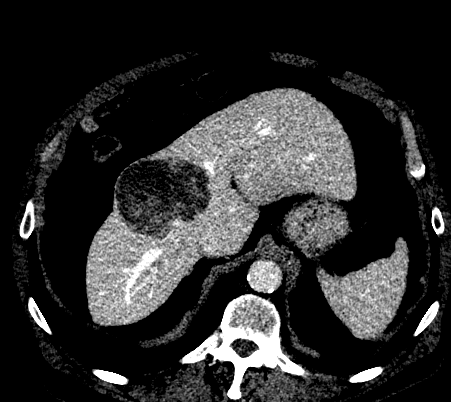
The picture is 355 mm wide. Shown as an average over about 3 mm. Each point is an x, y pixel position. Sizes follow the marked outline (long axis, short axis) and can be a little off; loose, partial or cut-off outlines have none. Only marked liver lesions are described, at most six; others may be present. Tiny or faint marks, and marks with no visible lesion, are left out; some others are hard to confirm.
CT of the liver, portal venous phase, transverse slice, liver window.
A hypoattenuating mass is seen in the liver, subcapsular; it measures about 7.5 x 6.2 cm on this slice. Its attenuation is about 50 HU; the adjacent liver is about 130 HU. It enhances only in part. Its margin is well defined.